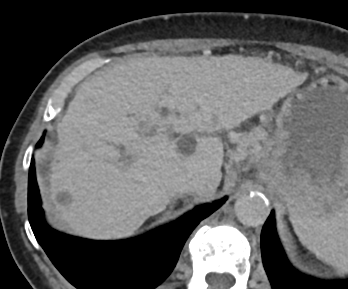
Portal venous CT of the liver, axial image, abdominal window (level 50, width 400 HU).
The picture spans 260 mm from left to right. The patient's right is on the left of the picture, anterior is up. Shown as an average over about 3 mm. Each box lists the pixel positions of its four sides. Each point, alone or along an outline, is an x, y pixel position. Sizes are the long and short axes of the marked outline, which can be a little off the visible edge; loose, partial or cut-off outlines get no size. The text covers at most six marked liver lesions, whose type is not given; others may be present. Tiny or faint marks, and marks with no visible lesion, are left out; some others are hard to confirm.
{"findings": "This slice shows at least two marked liver lesions. (1) 17 by 16 mm round hypoattenuating focal lesion in the liver, within left=176, top=134, right=196, bottom=155. (2) Hypoattenuating lesion, 12 by 10 mm, in the right liver lobe, posteriorly, within left=56, top=191, right=71, bottom=204.", "appearance": "Lesion 1's attenuation is about 15 HU; the adjacent liver is about 95 HU. Its margin is well defined.", "impression": "Multiple liver lesions, up to 1.7 cm here."}